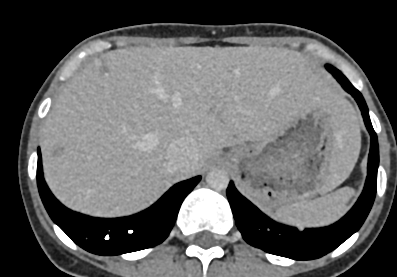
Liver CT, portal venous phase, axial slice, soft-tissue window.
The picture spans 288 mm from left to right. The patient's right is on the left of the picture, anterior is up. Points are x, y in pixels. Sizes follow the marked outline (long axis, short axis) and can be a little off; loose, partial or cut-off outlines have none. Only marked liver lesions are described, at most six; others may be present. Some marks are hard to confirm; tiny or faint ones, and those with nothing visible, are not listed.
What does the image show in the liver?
Two marked liver lesions are seen on this slice. (1) Hypoattenuating focal lesion, 1.0 x 0.8 cm, in the right hepatic lobe, at (56, 151). (2) Hypoattenuating, poorly enhancing focal lesion, 1.0 x 0.6 cm, in the liver, at (104, 68).
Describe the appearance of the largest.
Lesion 1 measures about 65 HU against about 95 HU in the liver around it.